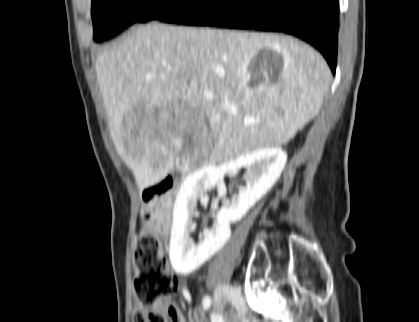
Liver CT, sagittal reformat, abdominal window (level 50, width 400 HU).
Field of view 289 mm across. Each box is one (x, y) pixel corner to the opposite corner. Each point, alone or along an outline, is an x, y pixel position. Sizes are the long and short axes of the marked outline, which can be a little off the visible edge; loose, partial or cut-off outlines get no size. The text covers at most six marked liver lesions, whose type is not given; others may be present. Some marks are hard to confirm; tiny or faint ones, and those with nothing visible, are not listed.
FINDINGS: This plane shows two marked liver lesions. (1) Hypoattenuating lesion, 67 by 54 mm, in the liver, within (121, 96) to (216, 170). (2) Hypoattenuating mass lesion, in the right lobe, posteriorly, at (266, 66). Only its margin lies in this plane. Lesion 1's attenuation is about 105 HU; the adjacent liver is about 140 HU. It is heterogeneous, ranging from about 70 to 135 HU.
Conclusion: Two liver lesions, the largest 6.7 cm on this plane.